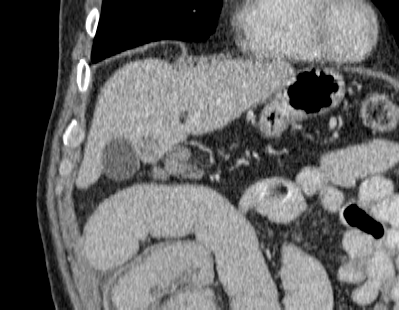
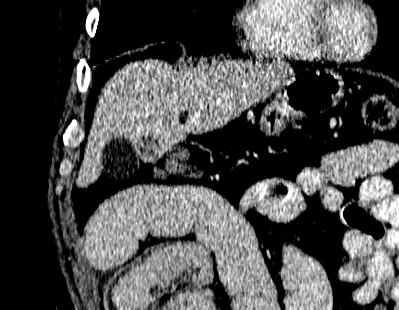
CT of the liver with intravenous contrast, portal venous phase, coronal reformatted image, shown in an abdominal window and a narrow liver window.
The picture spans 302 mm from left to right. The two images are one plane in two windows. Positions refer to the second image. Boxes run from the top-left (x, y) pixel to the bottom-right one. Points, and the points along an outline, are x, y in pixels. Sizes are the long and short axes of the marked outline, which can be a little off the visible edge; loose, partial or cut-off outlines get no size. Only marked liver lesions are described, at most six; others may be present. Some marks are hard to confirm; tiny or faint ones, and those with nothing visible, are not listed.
FINDINGS: This plane shows a rounded hypoattenuating lesion in the liver, about 21 by 19 mm. It is hypoattenuating to the liver parenchyma by about 35 HU (65 versus 100 HU). Its outline runs through 147,133 152,133 153,135 155,135 160,143 160,152 158,156 156,156 155,158 150,158 149,160 145,160 144,158 142,158 136,148 136,143 138,139 143,135 146,135.
Conclusion: Rounded hypoattenuating lesion in the liver, 2.1 cm on this plane.